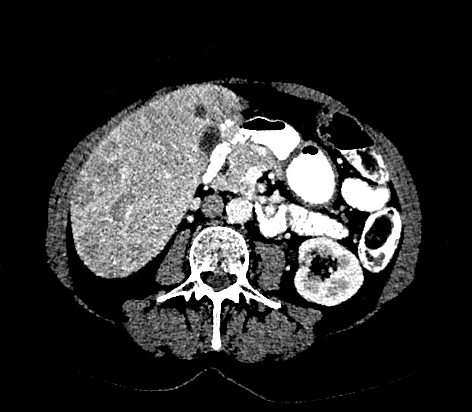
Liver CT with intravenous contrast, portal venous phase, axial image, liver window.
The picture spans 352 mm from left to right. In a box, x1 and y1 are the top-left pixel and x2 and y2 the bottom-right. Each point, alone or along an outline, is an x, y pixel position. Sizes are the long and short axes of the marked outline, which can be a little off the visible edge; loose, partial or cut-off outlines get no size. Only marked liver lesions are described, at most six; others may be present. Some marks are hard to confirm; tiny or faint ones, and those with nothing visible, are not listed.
This slice shows at least three marked liver lesions. (1) Hypoattenuating lesion, 18 by 18 mm, in the right hepatic lobe, within x1=71 y1=182 x2=93 y2=205. (2) Hypoattenuating focal lesion, 21 by 13 mm, in the right lobe, within x1=110 y1=195 x2=130 y2=219. (3) Round hypoattenuating focal lesion, 11 by 9 mm, in the left liver lobe, within x1=195 y1=105 x2=206 y2=118. Lesion 1 measures about 85 HU against about 105 HU in the liver around it.